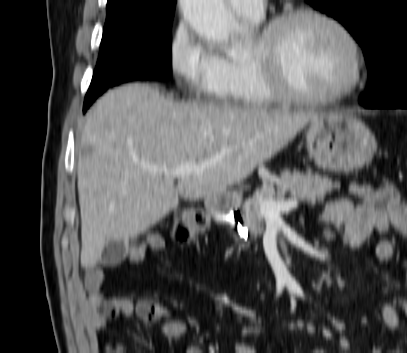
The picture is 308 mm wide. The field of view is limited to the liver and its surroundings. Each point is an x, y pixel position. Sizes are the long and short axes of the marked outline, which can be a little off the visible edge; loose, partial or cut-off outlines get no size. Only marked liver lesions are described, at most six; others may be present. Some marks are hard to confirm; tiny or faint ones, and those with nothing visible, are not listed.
CT abdomen, portal venous phase, coronal reformat, abdominal window (level 50, width 350 HU).
Rounded poorly enhancing, hypoattenuating lesion in the right lobe, about 1.2 x 1.1 cm. Its attenuation is about 50 HU; the adjacent liver is about 90 HU. It lies at (86, 151).